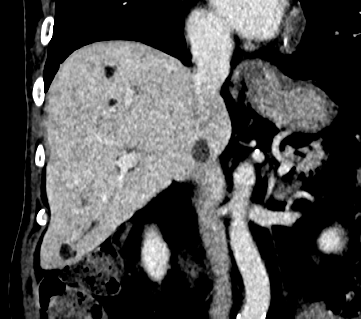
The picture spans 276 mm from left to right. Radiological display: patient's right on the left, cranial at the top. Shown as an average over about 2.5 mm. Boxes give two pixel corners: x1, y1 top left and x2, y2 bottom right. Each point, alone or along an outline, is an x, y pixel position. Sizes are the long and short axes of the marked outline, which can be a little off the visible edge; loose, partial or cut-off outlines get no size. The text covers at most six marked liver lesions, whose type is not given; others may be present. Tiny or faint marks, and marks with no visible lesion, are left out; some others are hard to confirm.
CT of the liver, portal venous phase, coronal reconstruction, narrow liver window (level 80, width 150 HU).
On this image: Four marked liver lesions are seen on this plane. (1) 19 x 16 mm poorly enhancing, hypoattenuating lesion in the liver, within x1=191 y1=138 x2=210 y2=162. (2) Rounded hypoattenuating lesion, 14 x 12 mm, in the right lobe, within x1=59 y1=244 x2=76 y2=260. (3) 10 x 8 mm hypoattenuating lesion in the right hepatic lobe, within x1=105 y1=67 x2=114 y2=77. (4) Hypoattenuating focal lesion, 6 mm, in the right liver lobe, within x1=109 y1=99 x2=115 y2=105. Lesion 4 is too small to characterize. Lesion 1 measures about 45 HU against about 100 HU in the liver around it. Its margin is well defined.
Conclusion: Multiple liver lesions, up to 1.9 cm here. All are hypoattenuating to the liver.